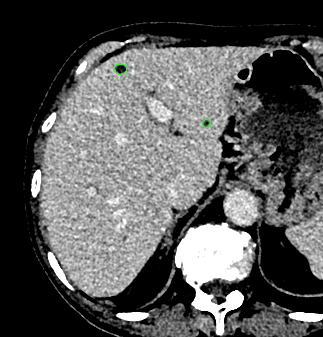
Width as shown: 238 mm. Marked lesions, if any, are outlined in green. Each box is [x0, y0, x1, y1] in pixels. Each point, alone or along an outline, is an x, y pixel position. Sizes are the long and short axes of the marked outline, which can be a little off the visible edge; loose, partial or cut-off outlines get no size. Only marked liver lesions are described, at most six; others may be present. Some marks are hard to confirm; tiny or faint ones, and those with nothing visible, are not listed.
CT of the liver, portal venous phase, axial slice, liver window, W 150 L 80.
Description: Two focal liver lesions are marked on this slice. (1) Hypoattenuating lesion, 0.8 cm, in the liver, at (120, 69). (2) 0.6 cm hypoattenuating lesion in the left lobe, at (206, 123). At this size, lesion 2 is too small to characterize.
Impression: Two liver lesions, the largest 8 mm on this slice.